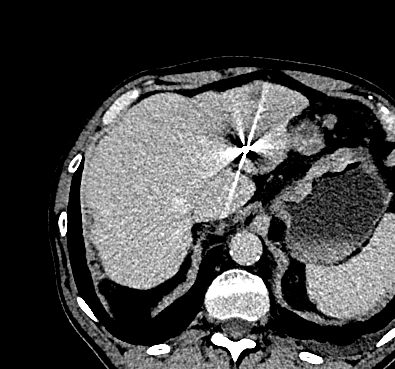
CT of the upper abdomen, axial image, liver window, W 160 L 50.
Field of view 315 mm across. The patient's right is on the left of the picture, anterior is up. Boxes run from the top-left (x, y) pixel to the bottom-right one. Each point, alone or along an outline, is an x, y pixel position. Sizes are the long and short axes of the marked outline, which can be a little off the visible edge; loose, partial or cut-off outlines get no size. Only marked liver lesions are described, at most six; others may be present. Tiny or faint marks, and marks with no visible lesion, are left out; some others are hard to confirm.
- Findings: This slice shows a hypoattenuating lesion in the left lobe, subcapsular, about 1.5 x 1.2 cm.
- Appearance: Its attenuation is about 50 HU; the adjacent liver is about 75 HU.
- Position: 254,83 259,83 261,85 261,96 258,100 250,99 247,94 249,86.
- Impression: Hypoattenuating lesion in the left lobe, 1.5 cm on this slice.